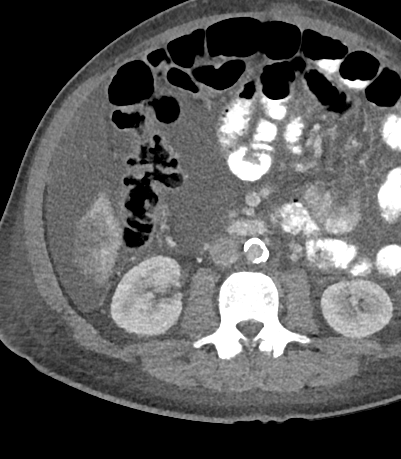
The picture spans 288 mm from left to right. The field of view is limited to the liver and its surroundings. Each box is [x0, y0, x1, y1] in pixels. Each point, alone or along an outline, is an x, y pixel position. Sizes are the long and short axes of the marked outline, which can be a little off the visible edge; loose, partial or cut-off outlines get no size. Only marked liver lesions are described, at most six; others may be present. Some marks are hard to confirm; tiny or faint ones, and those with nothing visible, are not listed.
CT abdomen, portal venous phase, axial image, soft-tissue window, W 400 L 50.
On this image: An ovoid poorly enhancing, hypoattenuating mass is seen in the right hepatic lobe; it measures about 3.7 x 2.7 cm on this slice. It measures about 50 HU against about 90 HU in the liver around it. Location on the image: [73, 218, 111, 269].
Summary: Ovoid poorly enhancing, hypoattenuating mass in the right hepatic lobe, 3.7 cm on this slice.